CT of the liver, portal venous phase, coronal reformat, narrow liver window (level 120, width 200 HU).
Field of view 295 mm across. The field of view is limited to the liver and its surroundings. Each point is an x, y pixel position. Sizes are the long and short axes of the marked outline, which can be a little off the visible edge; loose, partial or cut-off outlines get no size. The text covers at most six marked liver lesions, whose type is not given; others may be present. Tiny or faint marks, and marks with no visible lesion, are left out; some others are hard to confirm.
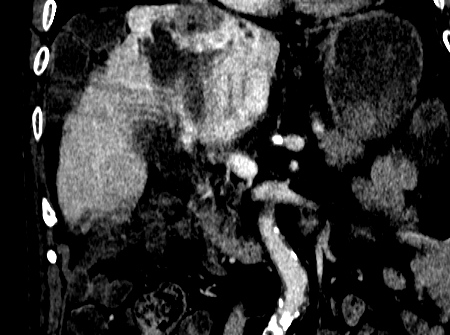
Description: Large heterogeneously enhancing mass lesion in the liver, subcapsular. It is partially enhancing, ranging from about 30 to 185 HU. Location on the image: (198, 57).
IMPRESSION: Large heterogeneously enhancing mass lesion in the liver on this plane.